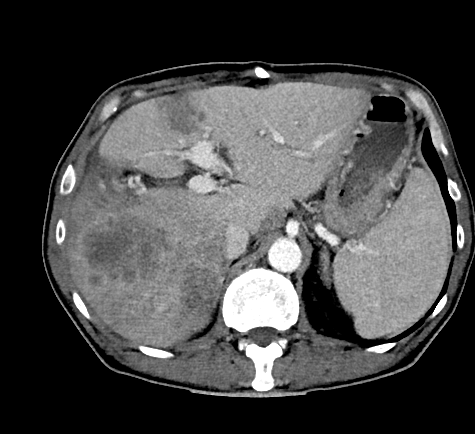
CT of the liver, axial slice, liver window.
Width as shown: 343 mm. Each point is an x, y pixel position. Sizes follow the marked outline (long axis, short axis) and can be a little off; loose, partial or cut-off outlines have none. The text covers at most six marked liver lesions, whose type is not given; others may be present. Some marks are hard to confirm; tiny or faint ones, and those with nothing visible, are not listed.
On this image: This slice shows at least three marked areas, which belong to at least two liver lesions. (1a) 7.1 x 5.0 cm hypoattenuating part in the right hepatic lobe, at (126, 247). (1b) 4.6 x 3.1 cm oval slightly hypoattenuating part mainly in the right lobe, at (201, 287). (2) Hypoattenuating lesion in the liver, at (180, 109). Part 1a's attenuation is about 55 HU; the adjacent liver is about 75 HU.
Summary: Multiple liver lesions. All are hypoattenuating to the liver.